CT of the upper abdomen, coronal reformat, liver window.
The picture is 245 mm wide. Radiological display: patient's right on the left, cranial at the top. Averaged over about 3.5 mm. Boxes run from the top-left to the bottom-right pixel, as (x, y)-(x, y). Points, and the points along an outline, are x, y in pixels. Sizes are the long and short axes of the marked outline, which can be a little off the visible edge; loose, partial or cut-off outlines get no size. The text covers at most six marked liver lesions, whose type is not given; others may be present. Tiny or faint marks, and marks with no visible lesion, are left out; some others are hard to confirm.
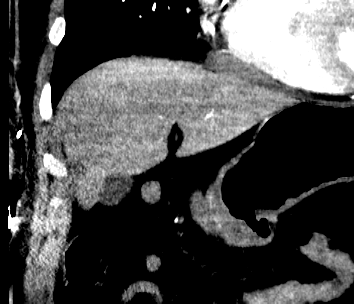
On this image: A hypoattenuating lesion is seen in the right lobe. Location on the image: (78, 169).
Impression: Hypoattenuating lesion in the right lobe on this plane.